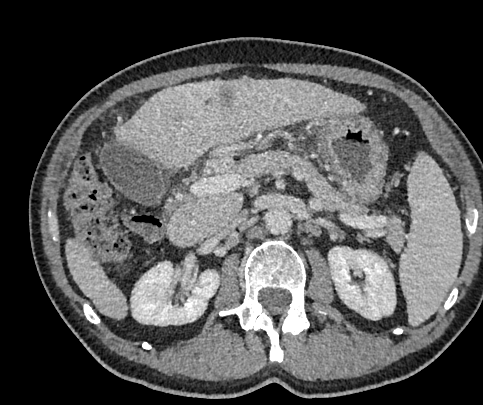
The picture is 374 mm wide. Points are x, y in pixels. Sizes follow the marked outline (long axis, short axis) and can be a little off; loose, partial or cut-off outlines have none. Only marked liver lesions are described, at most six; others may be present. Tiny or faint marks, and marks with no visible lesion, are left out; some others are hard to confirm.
CT of the upper abdomen, portal venous phase, transverse slice, soft-tissue window.
Description: There is a poorly enhancing, hypoattenuating lesion in the left lobe. This slice passes near its lower end. Its attenuation is about 55 HU; the adjacent liver is about 105 HU. Location on the image: (228, 95).
IMPRESSION: Poorly enhancing, hypoattenuating lesion in the left lobe.